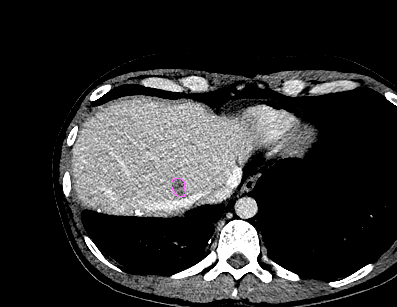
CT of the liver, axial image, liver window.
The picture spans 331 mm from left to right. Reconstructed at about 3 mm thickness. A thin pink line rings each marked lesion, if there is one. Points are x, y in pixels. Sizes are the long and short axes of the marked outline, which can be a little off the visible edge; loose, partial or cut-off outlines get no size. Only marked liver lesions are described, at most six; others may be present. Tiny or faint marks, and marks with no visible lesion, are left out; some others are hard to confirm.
An oval hypoattenuating focal lesion is seen in the right liver lobe; it measures about 15 x 10 mm on this slice. Its attenuation is about 60 HU; the adjacent liver is about 100 HU.